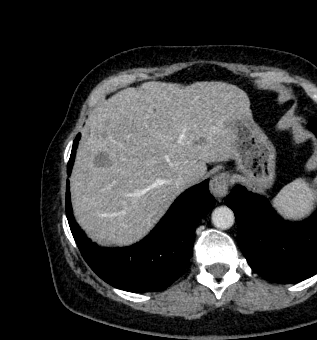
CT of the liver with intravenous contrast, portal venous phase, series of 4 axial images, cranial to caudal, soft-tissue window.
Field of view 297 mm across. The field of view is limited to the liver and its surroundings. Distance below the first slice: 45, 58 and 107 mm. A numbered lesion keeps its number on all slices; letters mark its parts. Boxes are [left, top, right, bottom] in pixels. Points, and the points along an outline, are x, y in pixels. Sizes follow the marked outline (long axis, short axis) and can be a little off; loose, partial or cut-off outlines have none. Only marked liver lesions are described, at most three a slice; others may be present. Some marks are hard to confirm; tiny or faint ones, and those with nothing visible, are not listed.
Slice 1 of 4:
Four marked liver lesions are seen on this slice. (1) 1.7 x 1.6 cm round poorly enhancing, hypoattenuating focal lesion in the right hepatic lobe, within [94, 151, 110, 166]. (2) Ovoid poorly enhancing, hypoattenuating lesion, 1.3 x 0.8 cm, in the left hepatic lobe, within [193, 137, 206, 145]. (3) Hypoattenuating lesion, in the left hepatic lobe, subcapsular, at (180, 87). Lesion 1 is hypoattenuating to the liver parenchyma by about 50 HU (45 versus 95 HU).
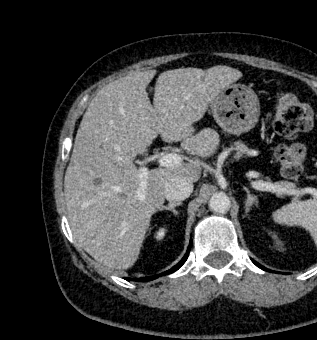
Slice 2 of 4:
Two marked liver lesions are seen on this slice. (4) Hypoattenuating lesion, 0.9 cm, in the right hepatic lobe, within [93, 177, 102, 185]. (5) 0.5 cm hypoattenuating lesion in the left liver lobe, within [201, 76, 204, 80]. At this size, both are too small to characterize.
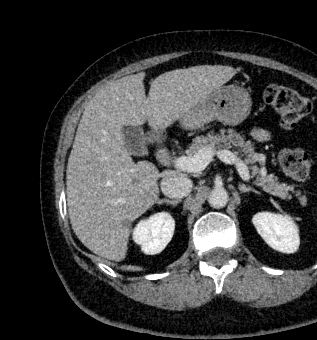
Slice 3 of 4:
(6) There is a hypoattenuating focal lesion in the right liver lobe, posteriorly, measuring about 0.7 cm. It is too small to characterize. Its bounding box is [122, 220, 128, 226].
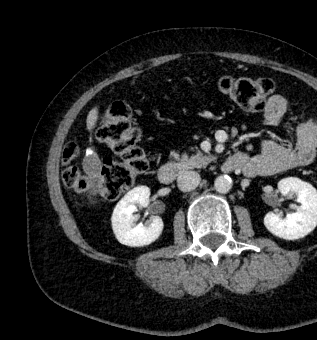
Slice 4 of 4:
(7) A lesion is seen in the right lobe; it measures about 2.2 x 1.7 cm on this slice. It lies within [84, 154, 101, 176].
Impression: The scan holds more than 15 marked liver lesions in both lobes. The largest spans 17 mm transverse, 22 mm anteroposterior and 23 mm craniocaudal, volume about 4.4 mL.